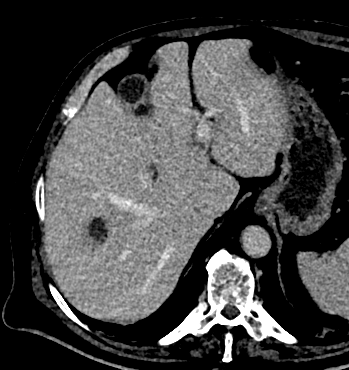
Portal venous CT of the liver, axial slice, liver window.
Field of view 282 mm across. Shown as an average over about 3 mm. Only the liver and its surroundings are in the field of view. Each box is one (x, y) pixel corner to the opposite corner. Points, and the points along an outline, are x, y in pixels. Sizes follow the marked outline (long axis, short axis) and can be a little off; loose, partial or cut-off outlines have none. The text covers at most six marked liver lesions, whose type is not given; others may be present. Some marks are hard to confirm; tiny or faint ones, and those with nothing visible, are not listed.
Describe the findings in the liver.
A rounded hypoattenuating lesion is seen in the right hepatic lobe. This slice passes near its upper end.
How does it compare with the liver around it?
It is hypoattenuating to the liver parenchyma by about 70 HU (30 versus 100 HU). It enhances only in part, measuring from about 15 to 75 HU.
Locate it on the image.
It lies at (96, 231).